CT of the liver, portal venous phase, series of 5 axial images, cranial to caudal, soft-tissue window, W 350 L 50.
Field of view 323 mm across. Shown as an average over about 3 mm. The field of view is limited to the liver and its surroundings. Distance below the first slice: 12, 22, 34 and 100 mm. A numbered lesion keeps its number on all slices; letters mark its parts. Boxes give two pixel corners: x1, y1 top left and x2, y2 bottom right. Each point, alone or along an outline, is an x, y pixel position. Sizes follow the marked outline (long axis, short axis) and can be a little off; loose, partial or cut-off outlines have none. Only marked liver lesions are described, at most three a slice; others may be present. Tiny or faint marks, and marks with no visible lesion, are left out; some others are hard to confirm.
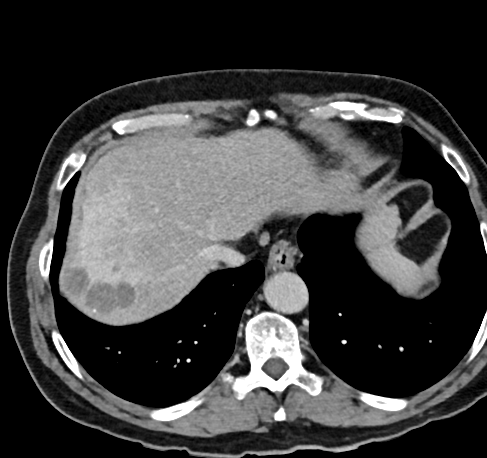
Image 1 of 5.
(1) Lobulated hypoattenuating, poorly enhancing mass lesion in the right hepatic lobe, toward the back, about 50 x 20 mm overall. It is hypoattenuating to the liver parenchyma by about 50 HU (55 versus 105 HU). Its outline is notched, as when neighboring lesions touch. Outline: 73,268 84,270 90,285 99,283 110,285 116,285 119,283 129,284 134,289 133,301 127,306 116,307 107,313 100,313 90,308 86,304 85,295 83,293 71,294 63,286 62,280 65,271.
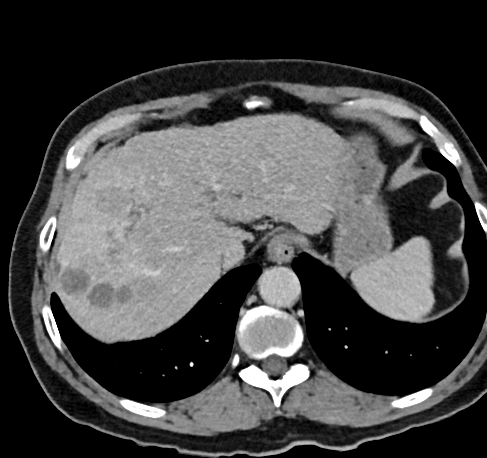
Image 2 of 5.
Three marked liver lesions are seen on this slice. (1) Poorly enhancing, hypoattenuating mass in the right hepatic lobe, 49 x 18 mm overall, outline 68,268 83,270 88,275 90,287 102,283 107,283 114,287 125,285 130,289 131,295 126,301 116,302 109,307 95,306 91,304 86,292 70,294 62,289 60,278 62,273. (2) Hypoattenuating focal lesion, 23 x 20 mm, in the right hepatic lobe, within x1=96 y1=187 x2=129 y2=215. (3) Hypoattenuating lesion, in the right liver lobe, at (113, 253). This slice passes near its upper end. Lesion 1 is hypoattenuating to the liver parenchyma by about 55 HU (45 versus 100 HU). Its outline is notched, as when neighboring lesions touch.
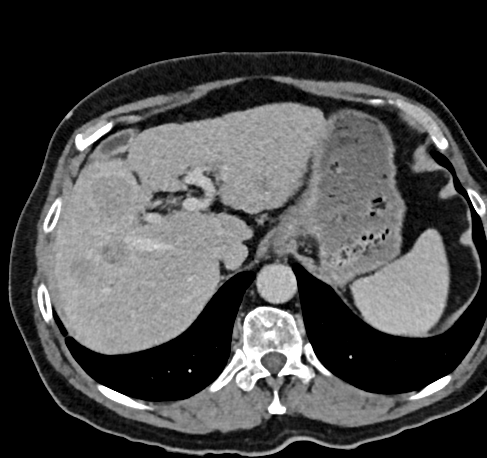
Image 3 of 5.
Four marked liver lesions are seen on this slice. (2) 29 x 26 mm round hypoattenuating lesion in the right lobe, within x1=92 y1=177 x2=131 y2=217. (3) 18 x 15 mm round hypoattenuating focal lesion in the right lobe, within x1=101 y1=241 x2=127 y2=264. (4) Round hypoattenuating focal lesion, 10 x 10 mm, in the left hepatic lobe, within x1=255 y1=177 x2=269 y2=191. Lesion 2's attenuation is about 80 HU; the adjacent liver is about 100 HU.
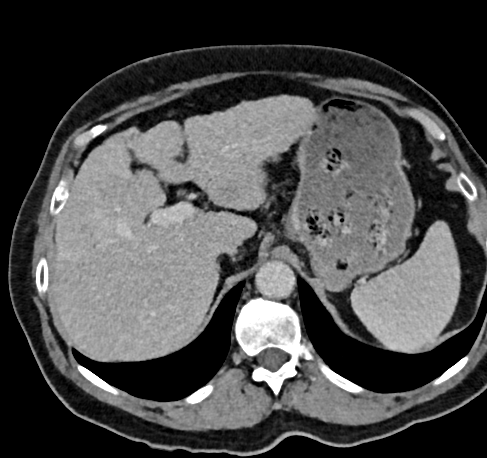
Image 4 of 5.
(5) This slice shows a rounded faintly hypoattenuating lesion in the liver, about 13 x 11 mm. Its attenuation is about 70 HU; the adjacent liver is about 85 HU. Its bounding box is x1=217 y1=187 x2=236 y2=203.
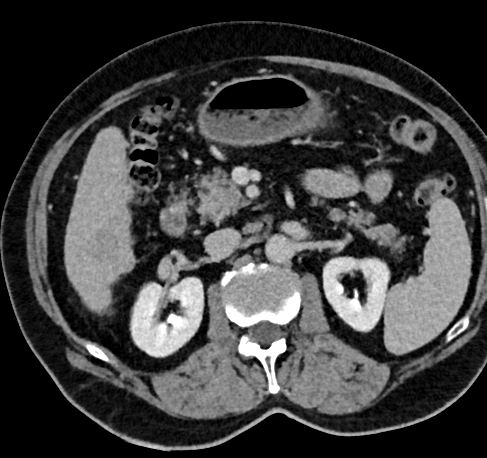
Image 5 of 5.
(6) A rounded mildly hypoattenuating lesion is seen in the right hepatic lobe; it measures about 20 x 19 mm on this slice. It is hypoattenuating to the liver parenchyma by about 15 HU (75 versus 90 HU). Its bounding box is x1=91 y1=231 x2=119 y2=259.
Impression: These slices show six marked liver lesions in both lobes. The largest spans 52 mm transverse, 36 mm anteroposterior and 34 mm craniocaudal, volume about 16 mL.